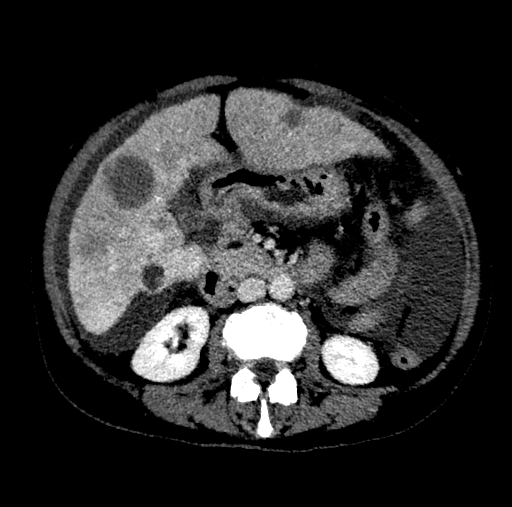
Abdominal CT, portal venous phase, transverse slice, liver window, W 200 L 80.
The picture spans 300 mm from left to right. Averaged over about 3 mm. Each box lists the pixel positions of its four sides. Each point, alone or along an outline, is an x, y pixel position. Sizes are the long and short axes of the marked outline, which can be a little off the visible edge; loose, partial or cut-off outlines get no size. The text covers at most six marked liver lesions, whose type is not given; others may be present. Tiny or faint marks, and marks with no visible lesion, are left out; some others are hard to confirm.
Description: Five focal liver lesions are marked on this slice. (1) Hypoattenuating, poorly enhancing lesion, 34 by 30 mm, mostly in the right hepatic lobe, outline (122, 154) (134, 155) (144, 160) (153, 173) (154, 187) (152, 194) (146, 202) (137, 207) (119, 206) (108, 193) (103, 182) (102, 170) (104, 165) (112, 158). (2) 14 by 12 mm round hypoattenuating lesion in the right lobe, outline (152, 264) (159, 266) (163, 271) (163, 275) (158, 285) (149, 287) (143, 281) (142, 272) (146, 266). (3) Poorly enhancing, hypoattenuating lesion, 12 by 10 mm, in the left lobe, outline (291, 110) (298, 110) (302, 116) (301, 122) (295, 126) (288, 126) (282, 120) (282, 116). (4) Hypoattenuating lesion, in the right lobe, at (163, 223). (5) Hypoattenuating lesion, in the right hepatic lobe, at (93, 243). It is larger on the slices below. Lesion 1 measures about 40 HU against about 90 HU in the liver around it.
IMPRESSION: Multiple liver lesions in both lobes, up to 3.4 cm here. All are hypoattenuating to the liver.